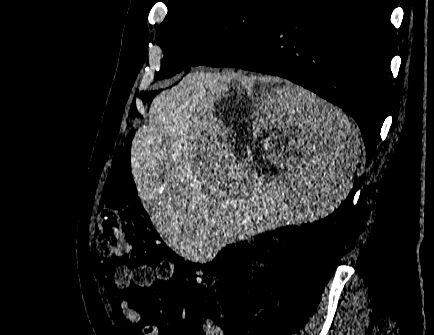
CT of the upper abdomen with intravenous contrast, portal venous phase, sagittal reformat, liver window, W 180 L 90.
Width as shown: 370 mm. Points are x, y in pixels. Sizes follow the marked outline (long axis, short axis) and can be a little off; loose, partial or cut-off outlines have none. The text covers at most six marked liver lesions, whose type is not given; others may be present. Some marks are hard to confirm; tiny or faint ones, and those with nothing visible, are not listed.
Findings: This plane shows a large hypoattenuating lesion in the right lobe, abutting the liver capsule. It measures about 70 HU against about 95 HU in the liver around it. It enhances only in part, measuring from about 20 to 100 HU. Location on the image: (255, 137).
IMPRESSION: Large hypoattenuating lesion in the right lobe on this plane.